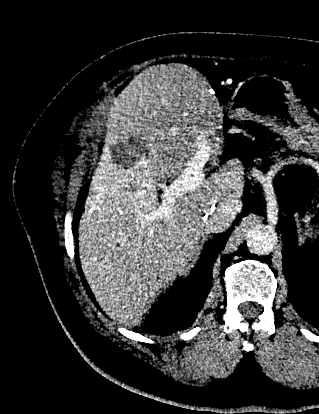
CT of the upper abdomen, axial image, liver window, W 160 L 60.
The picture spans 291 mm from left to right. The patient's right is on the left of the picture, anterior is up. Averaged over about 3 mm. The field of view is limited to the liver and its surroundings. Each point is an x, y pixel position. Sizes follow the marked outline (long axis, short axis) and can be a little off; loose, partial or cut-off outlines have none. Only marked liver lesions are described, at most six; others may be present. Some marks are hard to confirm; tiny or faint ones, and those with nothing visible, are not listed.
This slice shows two marked areas that join into one lesion outside it. (1a) Round hypoattenuating part in the right lobe, at (125, 154). This slice passes near its lower end. (1b) Hypoattenuating part in the right liver lobe, at (132, 188). It is larger on the slices above. Part 1a measures about 35 HU against about 80 HU in the liver around it.